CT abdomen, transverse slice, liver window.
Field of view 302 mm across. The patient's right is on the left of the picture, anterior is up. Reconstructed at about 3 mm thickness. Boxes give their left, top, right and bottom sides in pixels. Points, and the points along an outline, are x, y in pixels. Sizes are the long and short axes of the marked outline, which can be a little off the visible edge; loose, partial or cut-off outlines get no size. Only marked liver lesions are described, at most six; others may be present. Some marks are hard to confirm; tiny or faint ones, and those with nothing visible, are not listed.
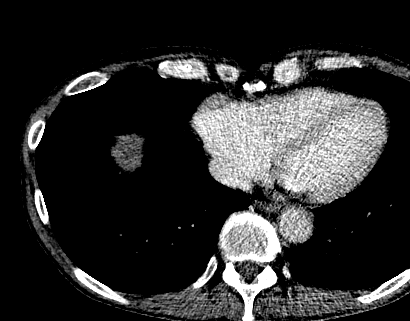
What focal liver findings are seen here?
A hypoattenuating lesion is seen in the right hepatic lobe. This slice passes near its upper end.
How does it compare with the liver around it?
Its attenuation is about 40 HU; the adjacent liver is about 110 HU.
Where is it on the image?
Location on the image: (130, 153).